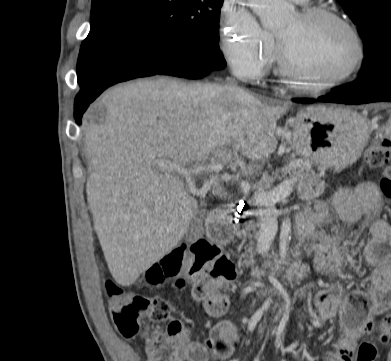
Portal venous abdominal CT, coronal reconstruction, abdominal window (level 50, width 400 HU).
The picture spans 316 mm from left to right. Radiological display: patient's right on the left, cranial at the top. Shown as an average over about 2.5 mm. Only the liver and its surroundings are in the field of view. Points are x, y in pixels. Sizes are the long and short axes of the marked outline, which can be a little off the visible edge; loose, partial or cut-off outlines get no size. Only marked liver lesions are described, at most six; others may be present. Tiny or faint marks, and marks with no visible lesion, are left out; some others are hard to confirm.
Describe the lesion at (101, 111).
Hypoattenuating, poorly enhancing focal lesion in the right hepatic lobe. It measures about 35 HU against about 75 HU in the liver around it.
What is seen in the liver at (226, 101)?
Lesion in the left liver lobe. This plane passes near its edge.